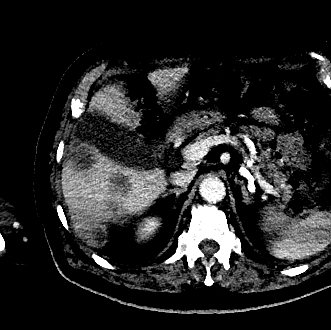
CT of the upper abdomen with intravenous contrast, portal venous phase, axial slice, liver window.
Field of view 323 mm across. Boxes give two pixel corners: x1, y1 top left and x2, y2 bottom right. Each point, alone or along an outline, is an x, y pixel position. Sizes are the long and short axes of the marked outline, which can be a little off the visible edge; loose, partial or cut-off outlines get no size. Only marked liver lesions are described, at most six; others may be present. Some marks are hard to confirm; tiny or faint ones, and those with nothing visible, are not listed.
- Findings: There are four marked areas on this slice; they are parts of three liver lesions. (1) 30 by 26 mm round poorly enhancing, hypoattenuating mass lesion in the right lobe, outline 74,143 78,143 90,148 95,154 96,161 90,168 86,170 76,170 67,162 66,160 67,153 72,144. (2) Hypoattenuating, poorly enhancing focal lesion, 23 by 22 mm, in the right hepatic lobe, outline 116,173 121,173 128,178 128,181 130,183 130,188 127,193 125,194 116,194 113,193 110,190 109,179. (3a) Hypoattenuating part, in the right liver lobe, posteriorly, subcapsular, at (99, 236). This slice passes near its lower end. (3b) Hypoattenuating part, in the right hepatic lobe, at (112, 206). This slice passes near its lower end.
- Appearance: Lesion 1 is hypoattenuating to the liver parenchyma by about 45 HU (35 versus 80 HU).
- Impression: Multiple liver lesions in the right lobe, up to 3.0 cm here. All are hypoattenuating to the liver.